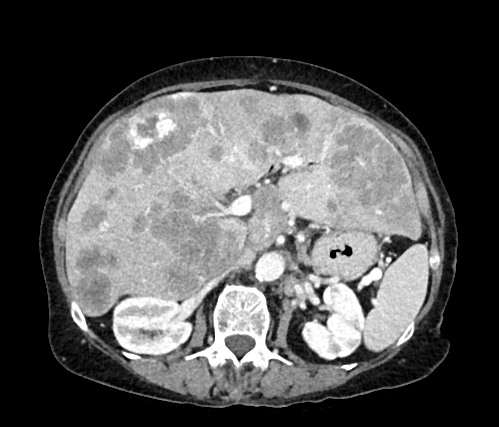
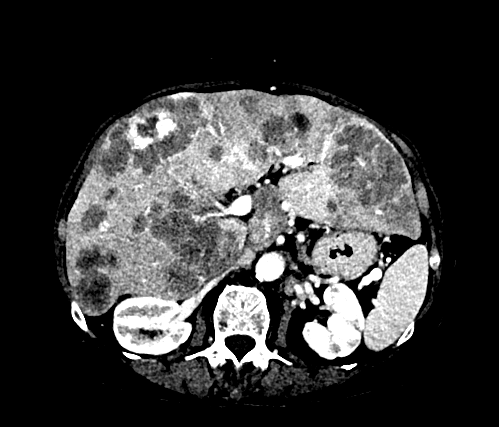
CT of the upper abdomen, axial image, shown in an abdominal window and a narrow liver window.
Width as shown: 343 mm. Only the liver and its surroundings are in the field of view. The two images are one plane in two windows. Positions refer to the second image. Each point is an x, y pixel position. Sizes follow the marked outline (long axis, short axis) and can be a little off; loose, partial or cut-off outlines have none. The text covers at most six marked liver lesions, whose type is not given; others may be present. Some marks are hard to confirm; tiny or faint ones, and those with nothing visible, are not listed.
- Findings: There are nine marked areas on this slice; they are parts of five liver lesions. (1a) Lobulated hypoattenuating part, 8.2 x 6.1 cm overall, in the left liver lobe, at (368, 170). (1b) Hypoattenuating part, 7.5 x 6.8 cm overall, in the liver, at (198, 243). (1c) Heterogeneous part, 8.2 x 4.1 cm, in the liver, at (145, 140). (2) Hypoattenuating lesion, 4.4 x 2.7 cm, in the right lobe, posteriorly, at (92, 292). (1d) Lobulated hypoattenuating part, 4.8 x 2.4 cm overall, in the left lobe, at (275, 131). (3) Ovoid hypoattenuating lesion, 2.0 x 1.4 cm, in the right lobe, at (94, 216).
- Appearance: Part 1a measures about 105 HU against about 135 HU in the liver around it. It could be a cluster of lesions or two adjacent lesions that have merged.
- Impression: Multiple liver lesions in both lobes, up to 8.2 cm here.